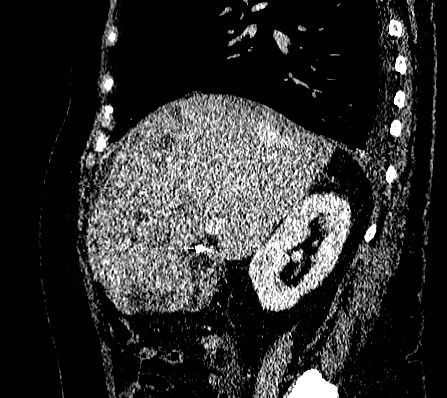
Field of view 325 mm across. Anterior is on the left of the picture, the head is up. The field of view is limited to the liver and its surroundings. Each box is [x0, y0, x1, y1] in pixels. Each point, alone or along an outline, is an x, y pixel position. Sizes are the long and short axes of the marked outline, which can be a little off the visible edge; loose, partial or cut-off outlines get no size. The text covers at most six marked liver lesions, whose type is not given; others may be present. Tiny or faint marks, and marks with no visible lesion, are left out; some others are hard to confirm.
Liver CT with intravenous contrast, portal venous phase, sagittal reformatted image, liver window.
Findings: This plane shows at least four marked liver lesions. (1) Mildly hypoattenuating mass in the liver, abutting the liver capsule, at (155, 137). (2) Hypoattenuating, poorly enhancing lesion, in the liver, subcapsular, at (153, 299). (3) Hypoattenuating focal lesion in the liver, at (186, 208). (4) Hypoattenuating focal lesion in the liver, at (183, 259). Lesion 1 measures about 70 HU against about 85 HU in the liver around it.
Impression: Multiple liver lesions. All are hypoattenuating to the liver.